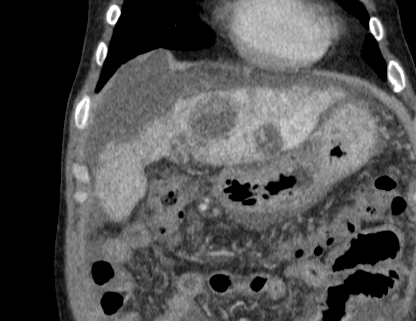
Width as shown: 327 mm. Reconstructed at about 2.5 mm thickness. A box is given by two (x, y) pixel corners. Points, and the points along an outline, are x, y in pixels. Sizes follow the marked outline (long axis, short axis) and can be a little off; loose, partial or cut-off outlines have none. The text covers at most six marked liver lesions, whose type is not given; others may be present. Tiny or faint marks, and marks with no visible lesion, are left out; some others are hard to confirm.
Portal venous liver CT, coronal reformat, soft-tissue window, W 400 L 50.
Two marked liver lesions are seen on this plane. (1) Hypoattenuating mass, 44 x 35 mm, in the left liver lobe, within (188, 93)-(236, 144). (2) 25 x 24 mm hypoattenuating lesion in the left lobe, within (254, 124)-(282, 153). Lesion 1's attenuation is about 30 HU; the adjacent liver is about 100 HU. It is partially enhancing, ranging from about 0 to 65 HU.